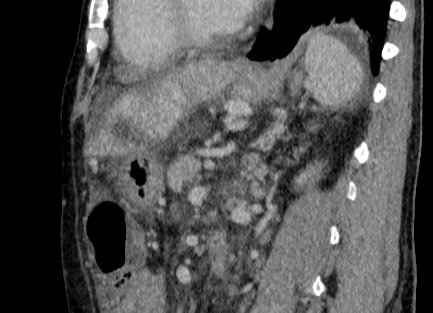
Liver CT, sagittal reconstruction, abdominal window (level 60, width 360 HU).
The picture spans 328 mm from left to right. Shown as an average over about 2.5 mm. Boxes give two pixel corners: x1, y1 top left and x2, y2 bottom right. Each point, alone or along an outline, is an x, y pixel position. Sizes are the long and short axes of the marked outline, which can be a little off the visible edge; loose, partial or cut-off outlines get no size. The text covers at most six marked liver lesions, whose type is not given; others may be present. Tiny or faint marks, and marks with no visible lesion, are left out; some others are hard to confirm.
FINDINGS: Hypoattenuating lesion in the left lobe, about 29 x 20 mm. Its attenuation is about 25 HU; the adjacent liver is about 75 HU. Its outline runs through 118,116 132,120 134,124 145,132 145,140 143,143 135,145 122,144 117,142 111,132 111,124.
Conclusion: Hypoattenuating lesion, 2.9 cm, in the left lobe.